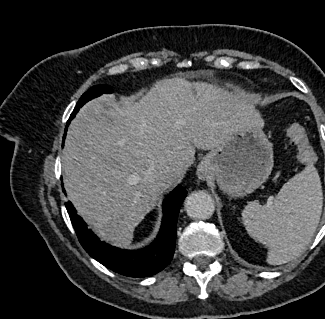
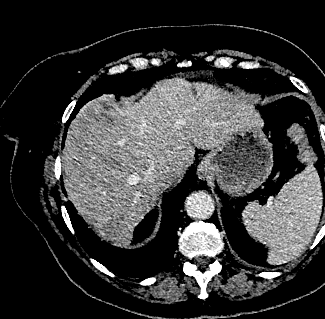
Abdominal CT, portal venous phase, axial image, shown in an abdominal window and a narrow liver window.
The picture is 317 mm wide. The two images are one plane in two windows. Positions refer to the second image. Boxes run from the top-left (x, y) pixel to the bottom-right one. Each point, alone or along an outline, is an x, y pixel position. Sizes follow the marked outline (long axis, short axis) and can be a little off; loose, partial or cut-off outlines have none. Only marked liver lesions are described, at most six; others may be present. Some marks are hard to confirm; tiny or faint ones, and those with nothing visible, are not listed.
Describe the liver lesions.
There is a faintly hypoattenuating lesion mainly in the right lobe.
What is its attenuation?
It is hypoattenuating to the liver parenchyma by about 10 HU (60 versus 70 HU).
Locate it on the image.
It lies at (105, 112).